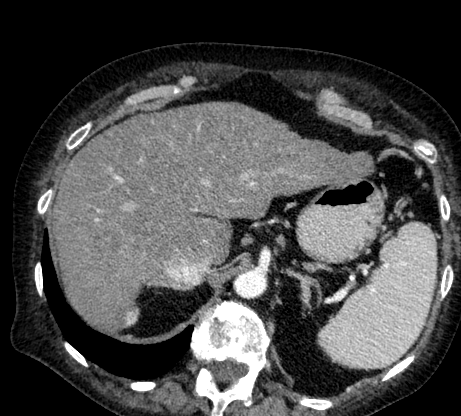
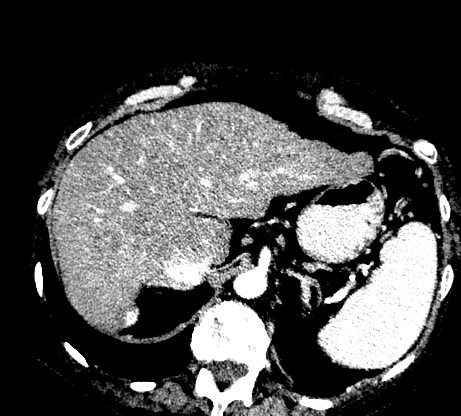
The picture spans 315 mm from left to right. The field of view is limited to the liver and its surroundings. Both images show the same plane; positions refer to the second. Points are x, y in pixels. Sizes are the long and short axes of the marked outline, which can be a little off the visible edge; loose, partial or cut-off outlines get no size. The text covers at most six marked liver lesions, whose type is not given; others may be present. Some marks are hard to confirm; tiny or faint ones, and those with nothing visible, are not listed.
Liver CT, axial image, shown in an abdominal window and a narrow liver window.
This slice shows a hyperattenuating focal lesion in the right hepatic lobe, posteriorly. Location on the image: (132, 317).